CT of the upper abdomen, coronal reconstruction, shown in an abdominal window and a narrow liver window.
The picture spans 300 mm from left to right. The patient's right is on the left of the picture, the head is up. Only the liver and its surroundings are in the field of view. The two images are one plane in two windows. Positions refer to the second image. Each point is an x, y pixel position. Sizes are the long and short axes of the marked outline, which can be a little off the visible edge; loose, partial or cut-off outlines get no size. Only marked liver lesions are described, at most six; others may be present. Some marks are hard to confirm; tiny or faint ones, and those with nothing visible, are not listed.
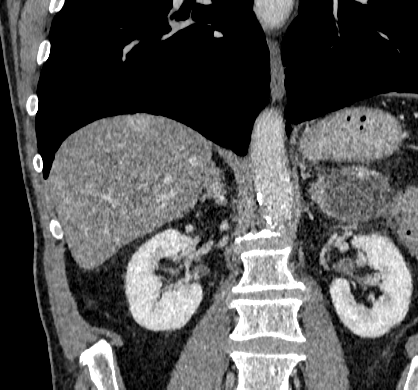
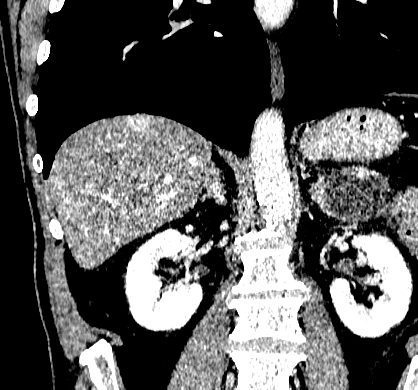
This plane shows a hyperattenuating focal lesion in the right liver lobe, subcapsular, about 15 by 14 mm. It measures about 90 HU against about 55 HU in the liver around it.